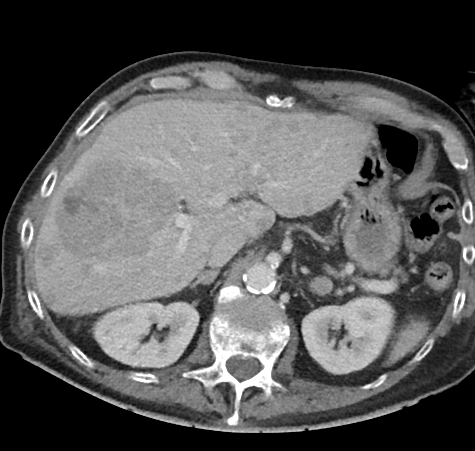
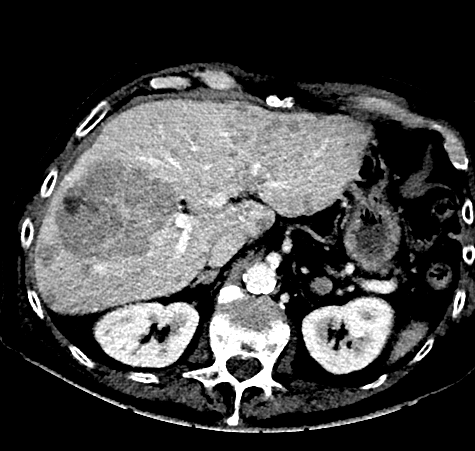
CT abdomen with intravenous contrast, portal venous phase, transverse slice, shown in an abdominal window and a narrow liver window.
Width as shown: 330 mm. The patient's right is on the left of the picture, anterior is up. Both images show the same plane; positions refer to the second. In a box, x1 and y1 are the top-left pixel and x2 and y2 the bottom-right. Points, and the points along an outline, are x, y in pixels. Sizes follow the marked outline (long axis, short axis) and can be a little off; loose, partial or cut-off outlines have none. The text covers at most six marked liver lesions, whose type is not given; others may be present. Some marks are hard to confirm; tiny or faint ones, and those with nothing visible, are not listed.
On this image: A hypoattenuating lesion is seen mostly in the right hepatic lobe; it measures about 10.6 x 7.3 cm on this slice. Its attenuation is about 85 HU; the adjacent liver is about 110 HU. Outline: 99,158 140,168 151,179 168,184 178,201 178,209 161,227 149,234 147,250 142,255 83,258 59,247 50,264 43,265 37,256 37,251 42,246 59,245 56,213 63,197 67,190 79,181 88,166.
Conclusion: Hypoattenuating lesion, 10.6 cm, mostly in the right hepatic lobe.